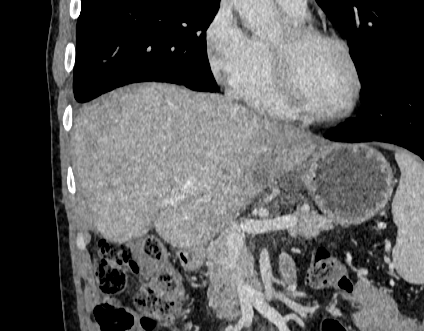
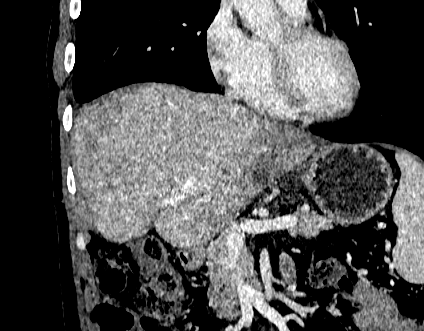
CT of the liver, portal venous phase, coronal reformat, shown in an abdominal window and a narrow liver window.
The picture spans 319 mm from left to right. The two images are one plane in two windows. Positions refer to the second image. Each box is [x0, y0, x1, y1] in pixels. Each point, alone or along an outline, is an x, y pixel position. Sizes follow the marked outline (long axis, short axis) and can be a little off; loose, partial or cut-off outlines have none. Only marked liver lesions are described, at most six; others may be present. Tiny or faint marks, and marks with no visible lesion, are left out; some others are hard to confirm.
FINDINGS: There is a hypoattenuating lesion in the liver. It measures about 30 HU against about 70 HU in the liver around it. Position: (260, 177).
Impression: Hypoattenuating lesion in the liver.